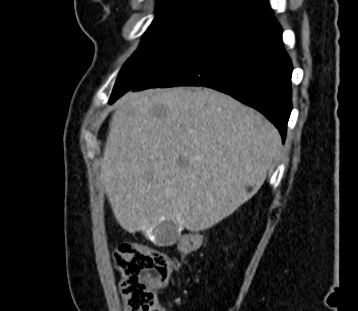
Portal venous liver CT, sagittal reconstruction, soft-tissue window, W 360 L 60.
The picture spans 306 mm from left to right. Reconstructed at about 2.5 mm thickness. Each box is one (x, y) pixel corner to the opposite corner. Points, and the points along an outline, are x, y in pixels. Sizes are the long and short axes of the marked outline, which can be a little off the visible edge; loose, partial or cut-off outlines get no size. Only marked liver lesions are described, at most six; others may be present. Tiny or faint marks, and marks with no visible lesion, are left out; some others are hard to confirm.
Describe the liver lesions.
At least five marked liver lesions are seen on this plane. (1) Poorly enhancing, hypoattenuating focal lesion in the right lobe, abutting the liver capsule, at (165, 233). (2) 16 by 15 mm round hypoattenuating focal lesion in the right hepatic lobe, within (151, 103) to (168, 119). (3) Poorly enhancing, hypoattenuating focal lesion, 12 by 10 mm, in the right liver lobe, within (177, 155) to (188, 167). (4) Hypoattenuating lesion, 11 by 9 mm, in the right hepatic lobe, within (144, 169) to (153, 181). (5) Hypoattenuating focal lesion, 8 mm, in the right lobe, toward the back, within (245, 185) to (254, 192).
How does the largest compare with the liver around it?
Lesion 1 is hypoattenuating to the liver parenchyma by about 40 HU (40 versus 80 HU).